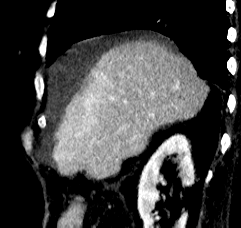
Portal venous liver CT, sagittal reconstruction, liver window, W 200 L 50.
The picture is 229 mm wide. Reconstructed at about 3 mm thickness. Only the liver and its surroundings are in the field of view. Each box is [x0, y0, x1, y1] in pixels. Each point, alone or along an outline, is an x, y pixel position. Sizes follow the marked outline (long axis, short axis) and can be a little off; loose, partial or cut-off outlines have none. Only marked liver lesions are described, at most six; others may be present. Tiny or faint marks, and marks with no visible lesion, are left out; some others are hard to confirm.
Large slightly hyperattenuating mass in the liver. It is hyperattenuating to the liver parenchyma by about 15 HU (95 versus 80 HU). It could be a cluster of lesions or two adjacent lesions that have merged. Location on the image: (81, 116).